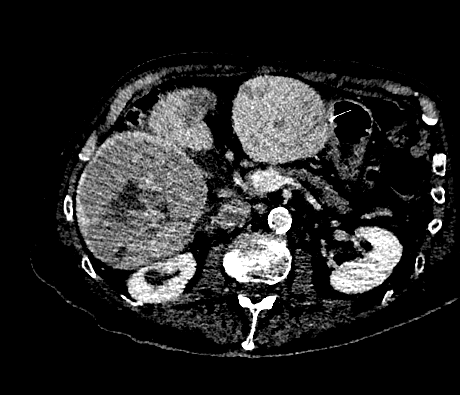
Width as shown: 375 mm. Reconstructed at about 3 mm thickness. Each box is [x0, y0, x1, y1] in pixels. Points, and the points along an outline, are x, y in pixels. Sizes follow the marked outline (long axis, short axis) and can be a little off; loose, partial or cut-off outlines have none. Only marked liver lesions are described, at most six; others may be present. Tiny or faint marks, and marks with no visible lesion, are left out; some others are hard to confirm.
Portal venous liver CT, axial slice, liver window.
FINDINGS: Three focal liver lesions are marked on this slice. (1) 109 x 100 mm round hypoattenuating mass lesion mostly in the right hepatic lobe, within [82, 137, 201, 259]. (2) Hypoattenuating lesion, 34 x 16 mm, in the liver, within [182, 90, 213, 127]. (3) Hypoattenuating lesion in the left lobe, at (278, 123). Lesion 1 measures about 85 HU against about 105 HU in the liver around it. It enhances unevenly, from about 40 to 110 HU.
Conclusion: Multiple liver lesions in both lobes, up to 10.9 cm here. All are hypoattenuating to the liver.